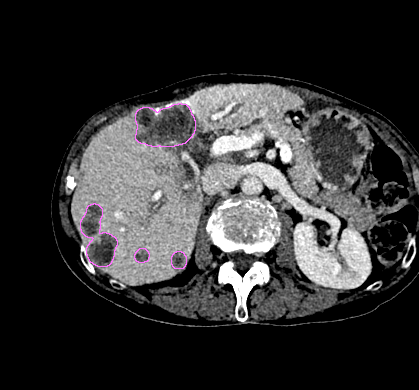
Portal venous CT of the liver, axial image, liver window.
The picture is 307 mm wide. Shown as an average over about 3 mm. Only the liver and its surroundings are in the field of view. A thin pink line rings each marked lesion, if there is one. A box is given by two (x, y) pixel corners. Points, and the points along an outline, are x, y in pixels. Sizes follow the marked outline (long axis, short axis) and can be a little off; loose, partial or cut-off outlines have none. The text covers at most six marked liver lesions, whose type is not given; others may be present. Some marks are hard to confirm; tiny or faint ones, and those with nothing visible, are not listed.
FINDINGS: Four marked liver lesions are seen on this slice. (1) Hypoattenuating, poorly enhancing lesion, 4.5 x 2.9 cm, in the liver, at (175, 125). (2) Poorly enhancing, hypoattenuating lesion, 4.6 x 2.2 cm overall, in the right liver lobe, at (100, 251). (3) Hypoattenuating, poorly enhancing lesion, 1.2 x 1.0 cm, in the right liver lobe, posteriorly, at (178, 260). (4) 1.0 x 1.0 cm rounded hypoattenuating lesion in the right lobe, posteriorly, at (142, 255). Lesion 1 is hypoattenuating to the liver parenchyma by about 50 HU (50 versus 100 HU).
Conclusion: Multiple liver lesions, up to 4.6 cm here. All are hypoattenuating to the liver.